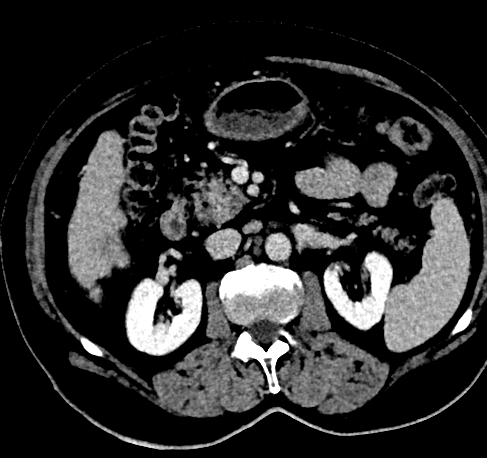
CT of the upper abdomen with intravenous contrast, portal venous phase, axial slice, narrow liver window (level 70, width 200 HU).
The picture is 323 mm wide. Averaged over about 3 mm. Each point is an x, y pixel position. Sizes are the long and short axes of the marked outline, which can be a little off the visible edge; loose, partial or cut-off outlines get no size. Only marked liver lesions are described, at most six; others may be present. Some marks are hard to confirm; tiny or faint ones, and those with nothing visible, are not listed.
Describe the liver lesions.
This slice shows a hypoattenuating lesion in the right liver lobe.
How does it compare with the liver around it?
It measures about 70 HU against about 90 HU in the liver around it.
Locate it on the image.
It lies at (106, 244).